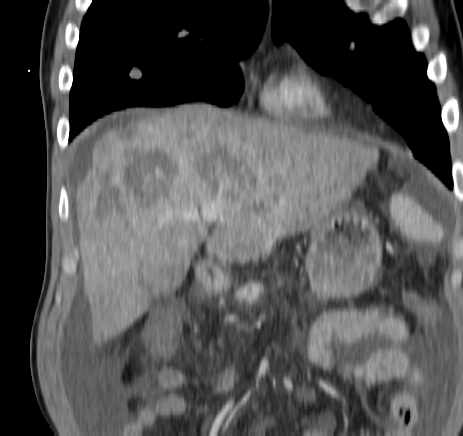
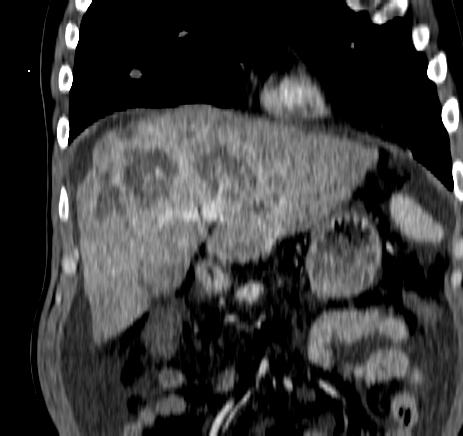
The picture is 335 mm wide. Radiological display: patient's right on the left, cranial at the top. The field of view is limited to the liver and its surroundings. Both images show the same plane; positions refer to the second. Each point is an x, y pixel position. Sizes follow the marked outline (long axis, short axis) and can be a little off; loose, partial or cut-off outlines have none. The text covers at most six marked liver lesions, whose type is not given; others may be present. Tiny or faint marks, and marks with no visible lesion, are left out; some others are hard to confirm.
CT of the upper abdomen, coronal reformat, shown in an abdominal window and a narrow liver window.
On this image: There are at least five marked areas on this plane; they are parts of at least two liver lesions. (1a) Lobulated hypoattenuating part, 70 x 46 mm overall, in the liver, at (145, 179). (1b) Large hypoattenuating part, in the left hepatic lobe, at (226, 171). (1c) Hypoattenuating part mainly in the right lobe, at (126, 129). (2) Mildly hypoattenuating focal lesion, in the liver, at (169, 275). (1d) Mildly hypoattenuating part in the left liver lobe, at (273, 197). Part 1a's attenuation is about 50 HU; the adjacent liver is about 80 HU. Its outline is notched, as when neighboring lesions touch.
Summary: Multiple liver lesions in both lobes. All are hypoattenuating to the liver.